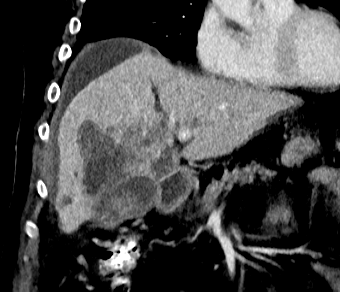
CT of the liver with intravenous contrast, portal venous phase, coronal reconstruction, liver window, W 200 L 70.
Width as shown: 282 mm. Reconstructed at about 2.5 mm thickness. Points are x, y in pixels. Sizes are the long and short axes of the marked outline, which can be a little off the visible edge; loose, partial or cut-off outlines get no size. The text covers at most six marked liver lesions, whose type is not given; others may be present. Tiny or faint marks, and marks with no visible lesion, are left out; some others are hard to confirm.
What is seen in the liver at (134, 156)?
Large hypoattenuating lesion in the liver.
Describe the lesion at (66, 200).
Round hypoattenuating, poorly enhancing lesion in the right lobe, about 1.1 x 0.9 cm. It is hypoattenuating to the liver parenchyma by about 50 HU (45 versus 95 HU).